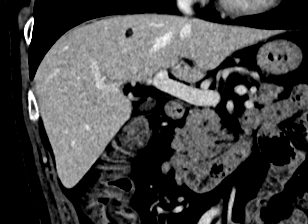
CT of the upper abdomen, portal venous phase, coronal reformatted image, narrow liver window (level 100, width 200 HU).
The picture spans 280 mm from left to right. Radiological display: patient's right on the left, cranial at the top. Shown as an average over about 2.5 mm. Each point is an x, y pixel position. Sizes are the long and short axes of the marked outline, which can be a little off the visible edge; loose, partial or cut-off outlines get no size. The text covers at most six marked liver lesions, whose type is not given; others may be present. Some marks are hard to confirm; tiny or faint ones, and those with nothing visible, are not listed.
- Findings: This plane shows an ovoid hypoattenuating focal lesion in the right liver lobe, about 10 by 7 mm.
- Appearance: It is hypoattenuating to the liver parenchyma by about 105 HU (20 versus 125 HU). Its margin is well defined.
- Position: (129, 32).
- Impression: Ovoid hypoattenuating focal lesion, 1.0 cm, in the right liver lobe.